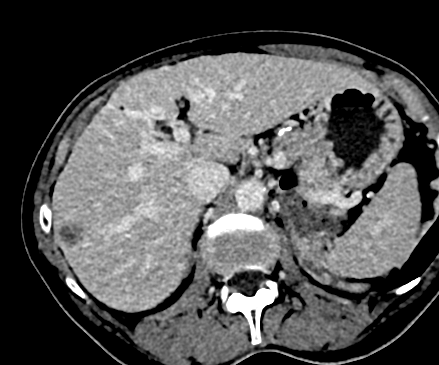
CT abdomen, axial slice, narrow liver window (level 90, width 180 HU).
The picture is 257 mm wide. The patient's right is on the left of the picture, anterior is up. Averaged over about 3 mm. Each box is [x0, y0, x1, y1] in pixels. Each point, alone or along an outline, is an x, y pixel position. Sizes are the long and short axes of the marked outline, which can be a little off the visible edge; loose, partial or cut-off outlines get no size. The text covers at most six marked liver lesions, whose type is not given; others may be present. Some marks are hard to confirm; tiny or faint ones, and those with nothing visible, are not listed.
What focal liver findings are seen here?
This slice shows a hypoattenuating focal lesion in the right hepatic lobe. This slice passes near its lower end.
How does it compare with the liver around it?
It measures about 65 HU against about 110 HU in the liver around it.
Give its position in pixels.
Location on the image: (70, 234).